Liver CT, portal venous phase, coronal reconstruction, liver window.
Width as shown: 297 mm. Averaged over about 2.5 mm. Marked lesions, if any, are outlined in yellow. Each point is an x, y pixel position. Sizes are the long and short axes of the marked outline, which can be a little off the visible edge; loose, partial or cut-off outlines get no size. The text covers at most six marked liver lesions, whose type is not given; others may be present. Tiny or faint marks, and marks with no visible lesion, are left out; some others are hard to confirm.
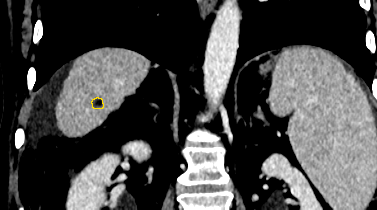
There is a hypoattenuating lesion in the right hepatic lobe, measuring about 9 mm.